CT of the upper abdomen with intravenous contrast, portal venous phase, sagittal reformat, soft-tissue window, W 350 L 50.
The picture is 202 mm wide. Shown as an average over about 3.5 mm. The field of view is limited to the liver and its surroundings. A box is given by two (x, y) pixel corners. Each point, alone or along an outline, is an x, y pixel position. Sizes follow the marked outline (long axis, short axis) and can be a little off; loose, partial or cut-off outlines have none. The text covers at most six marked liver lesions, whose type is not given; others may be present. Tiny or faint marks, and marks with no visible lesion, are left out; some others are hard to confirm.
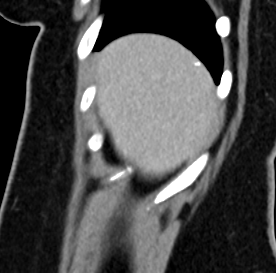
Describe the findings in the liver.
There is a hyperattenuating lesion in the right hepatic lobe, posteriorly, measuring about 7 by 5 mm. At this size it is too small to characterize.
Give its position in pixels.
Outline: (192, 61) (199, 61) (200, 66) (195, 66).